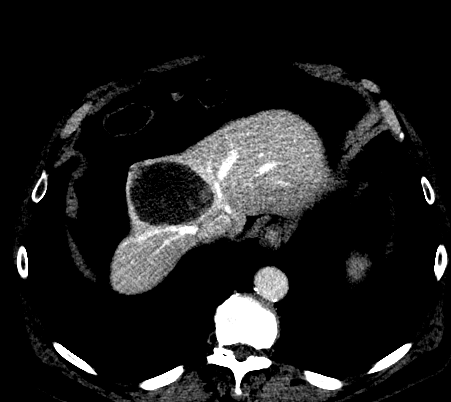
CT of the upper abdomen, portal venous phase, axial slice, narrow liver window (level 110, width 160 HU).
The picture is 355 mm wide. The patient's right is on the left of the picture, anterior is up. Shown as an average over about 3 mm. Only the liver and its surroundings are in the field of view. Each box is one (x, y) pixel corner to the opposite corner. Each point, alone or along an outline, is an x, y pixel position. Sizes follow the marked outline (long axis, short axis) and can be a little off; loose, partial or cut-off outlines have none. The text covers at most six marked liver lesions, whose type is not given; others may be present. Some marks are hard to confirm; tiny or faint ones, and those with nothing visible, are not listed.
On this image: A hypoattenuating mass lesion is seen in the liver; it measures about 68 by 51 mm on this slice. Its attenuation is about 35 HU; the adjacent liver is about 135 HU. It is well defined. Location on the image: (129, 161) to (213, 224).
Impression: Hypoattenuating mass lesion in the liver, up to 6.8 cm here.